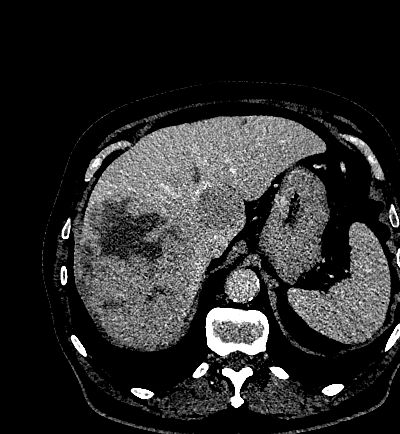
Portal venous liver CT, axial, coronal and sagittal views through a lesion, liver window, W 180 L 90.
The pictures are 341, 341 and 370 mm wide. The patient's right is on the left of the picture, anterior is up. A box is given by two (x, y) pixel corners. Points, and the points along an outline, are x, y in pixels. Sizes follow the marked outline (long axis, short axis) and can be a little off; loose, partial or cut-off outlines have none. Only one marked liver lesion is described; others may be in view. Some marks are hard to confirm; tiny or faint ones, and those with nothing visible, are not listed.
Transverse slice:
Rounded hypoattenuating lesion mostly in the left hepatic lobe, about 44 by 38 mm. It measures about 80 HU against about 100 HU in the liver around it. Its bounding box is (198, 187)-(242, 229).
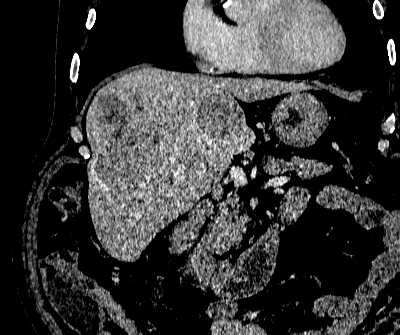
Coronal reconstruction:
40 by 39 mm. It lies within (198, 92)-(242, 138).
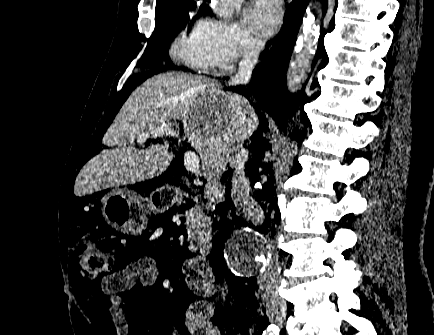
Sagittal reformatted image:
42 by 36 mm. Its bounding box is (187, 93)-(229, 138).
Conclusion: The lesion has a longest axial diameter of 44 mm over all slices, spans 41 mm from top to bottom and holds about 31 mL.